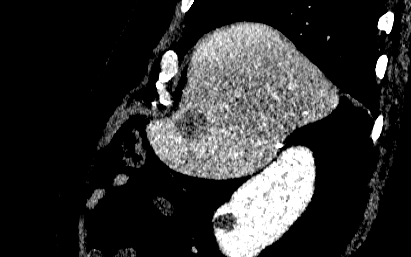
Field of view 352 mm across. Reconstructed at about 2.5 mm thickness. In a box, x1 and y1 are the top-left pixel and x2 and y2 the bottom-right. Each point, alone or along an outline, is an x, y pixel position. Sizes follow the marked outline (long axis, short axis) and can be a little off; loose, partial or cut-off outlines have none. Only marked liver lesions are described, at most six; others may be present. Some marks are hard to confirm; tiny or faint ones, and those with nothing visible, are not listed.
Liver CT with intravenous contrast, portal venous phase, sagittal reformatted image, liver window.
Round hypoattenuating, poorly enhancing lesion in the right lobe, about 28 by 25 mm. It measures about 55 HU against about 100 HU in the liver around it. Its outline runs through 187,111 195,111 198,113 202,113 206,119 206,132 199,138 191,140 187,139 180,135 176,129 175,126 176,120 180,118.